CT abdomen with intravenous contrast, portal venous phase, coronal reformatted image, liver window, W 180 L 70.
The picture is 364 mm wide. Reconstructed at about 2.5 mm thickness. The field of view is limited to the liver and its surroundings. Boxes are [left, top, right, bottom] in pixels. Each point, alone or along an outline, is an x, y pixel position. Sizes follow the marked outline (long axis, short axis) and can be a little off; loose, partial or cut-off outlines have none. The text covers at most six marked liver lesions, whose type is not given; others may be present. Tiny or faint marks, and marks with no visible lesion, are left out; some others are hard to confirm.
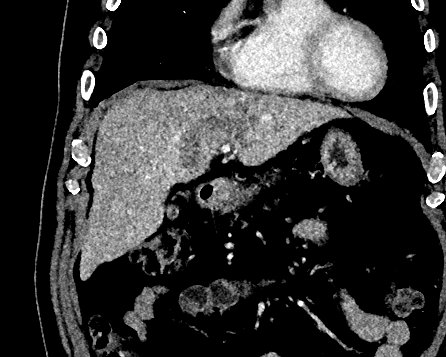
Findings: A large lobulated hypoattenuating lesion is seen mainly in the left lobe. Its attenuation is about 70 HU; the adjacent liver is about 90 HU. It could be a cluster of lesions or two adjacent lesions that have merged. It lies at (228, 117).
Conclusion: Large lobulated hypoattenuating lesion mainly in the left lobe.